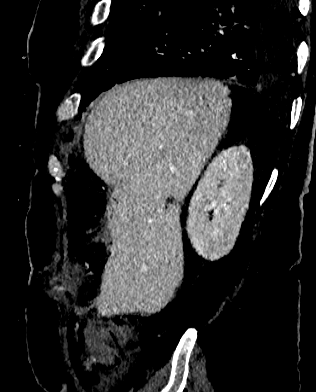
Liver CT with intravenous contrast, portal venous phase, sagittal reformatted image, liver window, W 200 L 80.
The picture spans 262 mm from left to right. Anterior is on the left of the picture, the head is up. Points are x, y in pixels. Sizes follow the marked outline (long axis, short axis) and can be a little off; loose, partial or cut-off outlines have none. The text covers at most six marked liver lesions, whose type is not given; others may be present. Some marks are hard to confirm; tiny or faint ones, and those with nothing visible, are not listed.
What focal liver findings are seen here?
No focal liver lesion is marked on this plane.